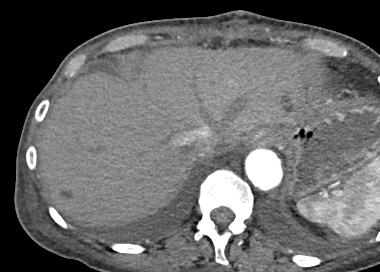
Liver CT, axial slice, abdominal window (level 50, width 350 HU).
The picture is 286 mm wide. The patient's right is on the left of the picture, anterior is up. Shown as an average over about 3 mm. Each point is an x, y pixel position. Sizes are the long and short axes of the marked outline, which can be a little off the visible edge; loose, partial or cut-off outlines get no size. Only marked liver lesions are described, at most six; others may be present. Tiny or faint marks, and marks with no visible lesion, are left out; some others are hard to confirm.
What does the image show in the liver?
At least two marked liver lesions are seen on this slice. (1) 1.2 x 0.7 cm oval hypoattenuating lesion in the left hepatic lobe, at (286, 101). (2) 1.0 x 0.6 cm ovoid hypoattenuating lesion in the right hepatic lobe, posteriorly, at (65, 194).
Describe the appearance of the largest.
Lesion 1's attenuation is about 25 HU; the adjacent liver is about 65 HU.